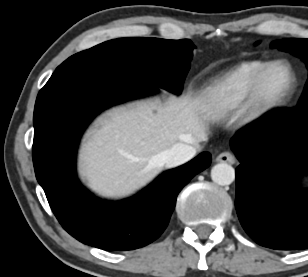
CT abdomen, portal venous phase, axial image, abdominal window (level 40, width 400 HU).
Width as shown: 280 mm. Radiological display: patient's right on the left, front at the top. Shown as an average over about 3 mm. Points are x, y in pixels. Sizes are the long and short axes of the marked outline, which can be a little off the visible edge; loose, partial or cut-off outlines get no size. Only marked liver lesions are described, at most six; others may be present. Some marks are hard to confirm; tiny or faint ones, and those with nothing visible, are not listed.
There is a hypoattenuating lesion in the liver, measuring about 4 mm. At this size it is too small to characterize. Location on the image: (155, 111).